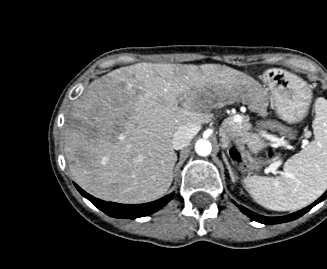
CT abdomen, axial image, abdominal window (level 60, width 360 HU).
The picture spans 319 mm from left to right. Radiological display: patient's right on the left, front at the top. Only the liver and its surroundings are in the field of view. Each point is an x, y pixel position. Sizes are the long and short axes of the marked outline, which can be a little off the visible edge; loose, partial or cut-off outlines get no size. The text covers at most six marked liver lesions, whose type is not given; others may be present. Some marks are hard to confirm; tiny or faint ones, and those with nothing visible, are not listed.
Description: At least two marked liver lesions are seen on this slice. (1) Large lobulated hypoattenuating mass lesion, in the right lobe, at (110, 109). (2) Large lobulated hypoattenuating mass, in the liver, at (203, 98). Lesion 1 is hypoattenuating to the liver parenchyma by about 25 HU (80 versus 105 HU). It may consist of adjoining lesions.
Summary: Multiple liver lesions.